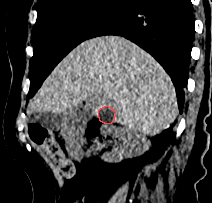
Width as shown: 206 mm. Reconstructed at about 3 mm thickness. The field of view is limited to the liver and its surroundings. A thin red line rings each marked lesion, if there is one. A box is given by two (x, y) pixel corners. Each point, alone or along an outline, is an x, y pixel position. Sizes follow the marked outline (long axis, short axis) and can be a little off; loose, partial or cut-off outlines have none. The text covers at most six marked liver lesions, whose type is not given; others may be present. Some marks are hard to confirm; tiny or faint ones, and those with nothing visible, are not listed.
CT of the liver, sagittal reconstruction, narrow liver window (level 50, width 180 HU).
FINDINGS: A rounded hypoattenuating focal lesion is seen in the right lobe, abutting the liver capsule; it measures about 16 by 14 mm on this plane. Its attenuation is about 5 HU; the adjacent liver is about 55 HU.
Conclusion: Rounded hypoattenuating focal lesion, 1.6 cm, in the right lobe.